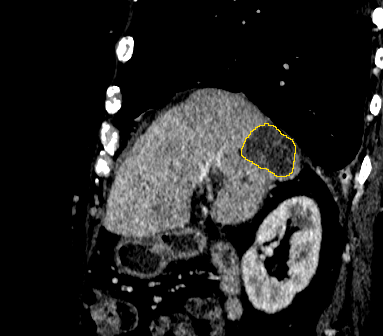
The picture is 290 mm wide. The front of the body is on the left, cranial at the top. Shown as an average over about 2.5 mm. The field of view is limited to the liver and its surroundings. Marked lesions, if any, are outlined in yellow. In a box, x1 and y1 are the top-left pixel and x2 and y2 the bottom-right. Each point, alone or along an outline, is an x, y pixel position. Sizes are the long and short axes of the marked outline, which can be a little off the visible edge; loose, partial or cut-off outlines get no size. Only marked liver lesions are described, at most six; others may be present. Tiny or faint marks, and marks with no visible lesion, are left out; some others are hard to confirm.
CT of the upper abdomen with intravenous contrast, portal venous phase, sagittal reformat, narrow liver window (level 100, width 180 HU).
Findings: There is a hypoattenuating, poorly enhancing lesion in the right liver lobe, toward the back, measuring about 42 x 33 mm. It is hypoattenuating to the liver parenchyma by about 55 HU (45 versus 100 HU).
Conclusion: Hypoattenuating, poorly enhancing lesion in the right liver lobe, 4.2 cm on this plane.